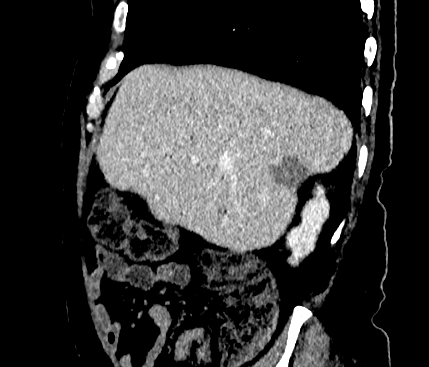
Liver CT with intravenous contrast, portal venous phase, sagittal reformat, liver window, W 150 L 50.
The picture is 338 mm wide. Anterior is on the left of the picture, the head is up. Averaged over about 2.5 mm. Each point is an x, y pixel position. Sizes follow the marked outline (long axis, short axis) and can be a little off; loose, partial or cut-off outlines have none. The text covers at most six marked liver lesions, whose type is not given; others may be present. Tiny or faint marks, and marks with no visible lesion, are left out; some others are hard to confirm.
FINDINGS: Hypoattenuating, poorly enhancing mass in the right liver lobe, posteriorly, about 30 x 25 mm. Its attenuation is about 40 HU; the adjacent liver is about 75 HU.
Summary: Hypoattenuating, poorly enhancing mass in the right liver lobe, up to 3.0 cm here.